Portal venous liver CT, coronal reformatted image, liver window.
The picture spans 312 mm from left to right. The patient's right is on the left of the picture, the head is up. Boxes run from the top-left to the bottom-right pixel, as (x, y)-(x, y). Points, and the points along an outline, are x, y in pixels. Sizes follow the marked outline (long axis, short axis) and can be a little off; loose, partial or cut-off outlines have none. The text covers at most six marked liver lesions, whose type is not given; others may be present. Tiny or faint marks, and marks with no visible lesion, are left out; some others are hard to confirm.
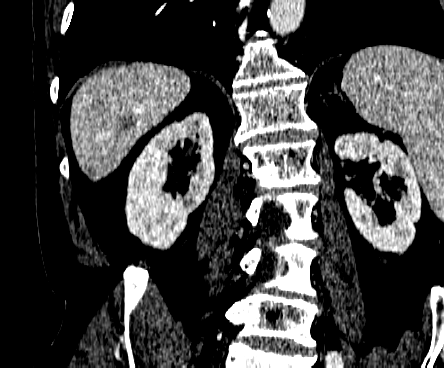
This plane shows a round hypoattenuating lesion in the right lobe, about 12 by 11 mm. It measures about 75 HU against about 120 HU in the liver around it. Its edge follows (121, 116) (131, 116) (134, 123) (132, 130) (127, 130) (126, 132) (121, 130) (119, 125).